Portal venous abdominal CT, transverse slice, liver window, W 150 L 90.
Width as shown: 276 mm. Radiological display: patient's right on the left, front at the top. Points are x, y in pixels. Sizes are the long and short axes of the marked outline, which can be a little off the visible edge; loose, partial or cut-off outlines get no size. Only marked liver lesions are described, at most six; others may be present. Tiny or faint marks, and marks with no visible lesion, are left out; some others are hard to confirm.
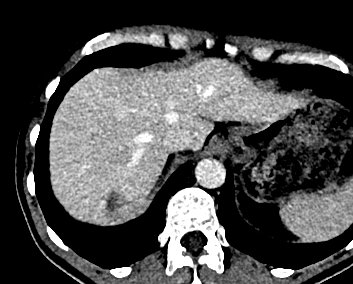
On this image: This slice shows a rounded hypoattenuating focal lesion in the right liver lobe, toward the back, about 18 x 15 mm. It measures about 70 HU against about 110 HU in the liver around it.
Conclusion: Rounded hypoattenuating focal lesion in the right liver lobe, 1.8 cm on this slice.